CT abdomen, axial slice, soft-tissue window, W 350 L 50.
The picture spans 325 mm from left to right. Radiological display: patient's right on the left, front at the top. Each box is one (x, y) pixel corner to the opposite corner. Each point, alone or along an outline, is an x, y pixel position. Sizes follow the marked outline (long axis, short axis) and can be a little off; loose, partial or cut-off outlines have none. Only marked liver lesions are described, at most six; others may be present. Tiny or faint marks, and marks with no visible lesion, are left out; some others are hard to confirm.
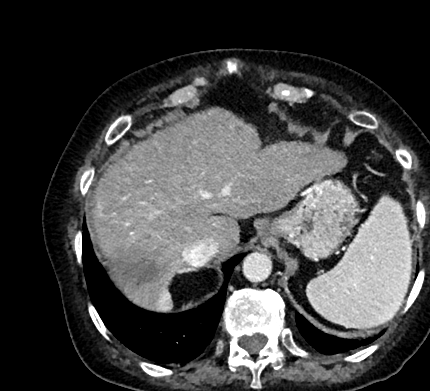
FINDINGS: This slice shows three marked liver lesions. (1) Hypoattenuating lesion, in the right lobe, at (136, 270). (2) 15 x 13 mm rounded hyperattenuating lesion in the right lobe, within (155, 292) to (171, 310). (3) 5 mm hypoattenuating focal lesion in the left lobe, within (236, 126) to (241, 130). At this size, lesion 3 is too small to characterize. Lesion 1's attenuation is about 30 HU; the adjacent liver is about 65 HU.
Impression: Multiple liver lesions in both lobes.